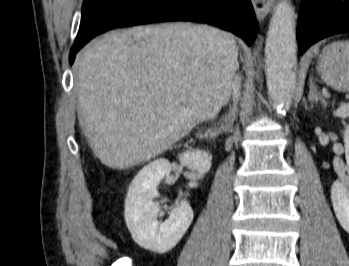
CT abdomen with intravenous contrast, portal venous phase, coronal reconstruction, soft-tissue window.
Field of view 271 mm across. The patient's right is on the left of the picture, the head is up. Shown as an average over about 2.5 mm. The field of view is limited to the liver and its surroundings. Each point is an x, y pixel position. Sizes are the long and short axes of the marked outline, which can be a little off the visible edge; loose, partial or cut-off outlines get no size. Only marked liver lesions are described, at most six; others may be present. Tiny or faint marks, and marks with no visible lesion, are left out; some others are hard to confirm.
On this image: No liver lesion is outlined on this plane.